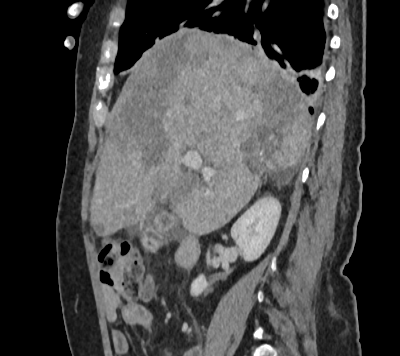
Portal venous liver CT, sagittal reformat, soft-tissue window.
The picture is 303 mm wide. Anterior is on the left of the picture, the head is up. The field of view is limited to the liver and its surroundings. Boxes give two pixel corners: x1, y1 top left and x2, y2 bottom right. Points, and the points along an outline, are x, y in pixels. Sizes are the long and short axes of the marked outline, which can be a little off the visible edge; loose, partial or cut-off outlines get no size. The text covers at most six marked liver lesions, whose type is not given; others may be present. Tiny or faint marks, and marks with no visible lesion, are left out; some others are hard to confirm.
This plane shows at least eight marked areas, which belong to at least four liver lesions. (1a) Poorly enhancing, hypoattenuating part in the liver, subcapsular, 101 x 43 mm overall, outline 172,37 182,38 191,55 202,50 208,54 201,65 188,62 180,71 166,113 168,151 160,163 145,165 139,145 119,148 116,123 129,95 133,71 159,42. (1b) Hypoattenuating, poorly enhancing part in the liver, 81 x 38 mm overall, outline 269,69 278,71 292,84 299,96 299,102 293,123 283,132 280,148 268,162 267,167 256,175 250,172 244,163 241,144 254,129 263,122 263,104 259,96 250,89 250,86 255,80 262,76 264,71. (1c) Hypoattenuating part, in the liver, at (182, 188). (1d) Hypoattenuating part in the liver, at (160, 191). (1e) 11 x 9 mm hypoattenuating part in the liver, subcapsular, within x1=220 y1=37 x2=233 y2=49. (2) Hypoattenuating lesion, in the liver, at (241, 82). Part 1a's attenuation is about 45 HU; the adjacent liver is about 75 HU. Its outline is notched, as when neighboring lesions touch.